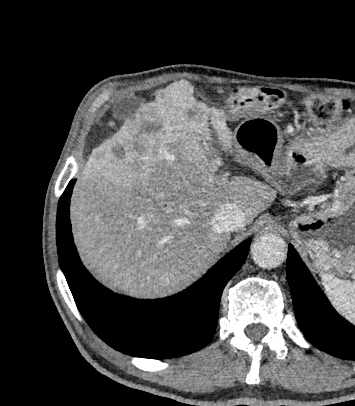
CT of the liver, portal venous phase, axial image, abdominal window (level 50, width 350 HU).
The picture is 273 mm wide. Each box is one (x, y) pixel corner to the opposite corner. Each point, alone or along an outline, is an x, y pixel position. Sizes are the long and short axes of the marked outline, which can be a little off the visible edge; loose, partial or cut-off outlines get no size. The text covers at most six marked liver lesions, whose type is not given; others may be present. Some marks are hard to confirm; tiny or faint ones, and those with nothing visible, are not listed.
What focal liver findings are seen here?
Four focal liver lesions are marked on this slice. (1) Lobulated hypoattenuating mass lesion, in the liver, at (150, 125). (2) Hypoattenuating lesion, 1.4 x 1.0 cm, in the left liver lobe, within (186, 107) to (203, 119). (3) 1.2 x 1.1 cm rounded poorly enhancing, hypoattenuating lesion in the right hepatic lobe, within (112, 143) to (125, 158). (4) Hyperattenuating lesion in the right liver lobe, at (167, 280).
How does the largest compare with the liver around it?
Lesion 1 is hypoattenuating to the liver parenchyma by about 25 HU (70 versus 95 HU). It is partially enhancing, ranging from about 35 to 105 HU. Its outline is notched, as when neighboring lesions touch.